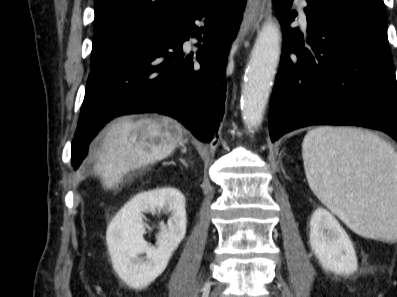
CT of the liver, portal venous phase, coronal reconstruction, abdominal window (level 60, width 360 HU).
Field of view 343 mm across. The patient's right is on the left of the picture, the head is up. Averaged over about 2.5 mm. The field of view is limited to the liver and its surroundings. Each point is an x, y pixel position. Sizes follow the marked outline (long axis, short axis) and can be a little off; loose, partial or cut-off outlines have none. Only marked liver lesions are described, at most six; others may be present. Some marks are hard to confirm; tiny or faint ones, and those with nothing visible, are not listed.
Hypoattenuating mass in the right hepatic lobe, subcapsular. Its attenuation is about 80 HU; the adjacent liver is about 115 HU. It enhances unevenly, from about 45 to 110 HU. Location on the image: (157, 131).